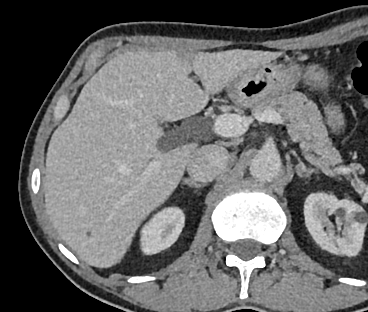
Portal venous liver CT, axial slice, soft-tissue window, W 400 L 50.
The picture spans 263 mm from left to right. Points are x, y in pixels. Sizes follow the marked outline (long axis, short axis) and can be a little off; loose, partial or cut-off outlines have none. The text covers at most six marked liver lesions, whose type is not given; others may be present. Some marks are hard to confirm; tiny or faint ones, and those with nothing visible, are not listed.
{"findings": "Hypoattenuating lesion in the right liver lobe, posteriorly, about 4 mm. It is too small to characterize.", "position": "It lies at (88, 233).", "impression": "Hypoattenuating lesion, 4 mm, in the right liver lobe."}